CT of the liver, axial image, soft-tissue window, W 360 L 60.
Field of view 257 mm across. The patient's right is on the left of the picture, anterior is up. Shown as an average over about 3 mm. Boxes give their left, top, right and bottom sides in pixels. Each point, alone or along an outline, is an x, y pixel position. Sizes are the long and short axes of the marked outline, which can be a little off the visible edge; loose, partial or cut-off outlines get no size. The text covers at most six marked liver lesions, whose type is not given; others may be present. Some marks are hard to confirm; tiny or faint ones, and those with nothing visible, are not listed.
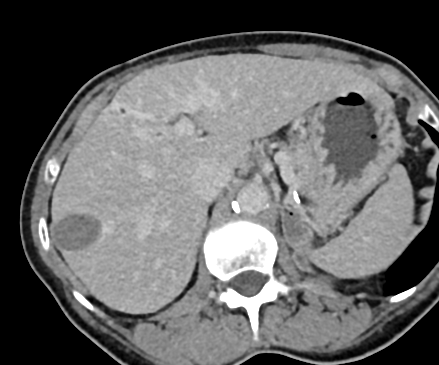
{"findings": "This slice shows a hypoattenuating focal lesion in the right liver lobe, about 28 x 22 mm.", "appearance": "It measures about 55 HU against about 110 HU in the liver around it. It is well circumscribed.", "position": "Its bounding box is left=54, top=214, right=99, bottom=249.", "impression": "Hypoattenuating focal lesion, 2.8 cm, in the right liver lobe."}